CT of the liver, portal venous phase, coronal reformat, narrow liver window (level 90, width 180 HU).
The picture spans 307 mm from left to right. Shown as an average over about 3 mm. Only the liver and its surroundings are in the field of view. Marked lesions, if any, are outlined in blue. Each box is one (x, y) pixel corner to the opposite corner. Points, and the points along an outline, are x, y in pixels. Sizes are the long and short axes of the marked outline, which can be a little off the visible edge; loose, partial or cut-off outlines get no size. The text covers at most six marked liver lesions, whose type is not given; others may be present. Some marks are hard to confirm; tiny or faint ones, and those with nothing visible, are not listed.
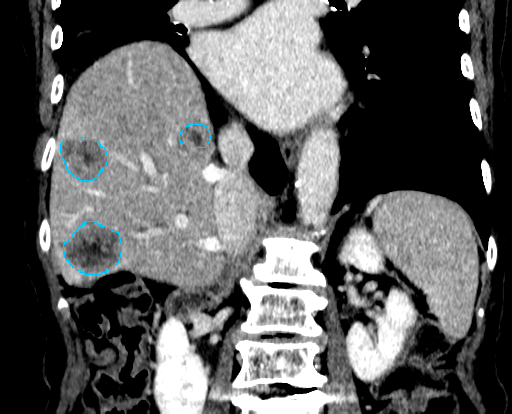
FINDINGS: Three marked liver lesions are seen on this plane. (1) Rounded hypoattenuating lesion, 3.4 x 3.1 cm, in the right lobe, at (93, 249). (2) Hypoattenuating lesion, 2.9 x 2.5 cm, in the right lobe, at (85, 158). (3) 1.8 x 1.3 cm ovoid hypoattenuating lesion in the right hepatic lobe, at (197, 135). Lesion 1 measures about 65 HU against about 105 HU in the liver around it. It is partially enhancing, ranging from about 30 to 85 HU.
Impression: Multiple liver lesions in the right lobe, up to 3.4 cm here. All are hypoattenuating to the liver.